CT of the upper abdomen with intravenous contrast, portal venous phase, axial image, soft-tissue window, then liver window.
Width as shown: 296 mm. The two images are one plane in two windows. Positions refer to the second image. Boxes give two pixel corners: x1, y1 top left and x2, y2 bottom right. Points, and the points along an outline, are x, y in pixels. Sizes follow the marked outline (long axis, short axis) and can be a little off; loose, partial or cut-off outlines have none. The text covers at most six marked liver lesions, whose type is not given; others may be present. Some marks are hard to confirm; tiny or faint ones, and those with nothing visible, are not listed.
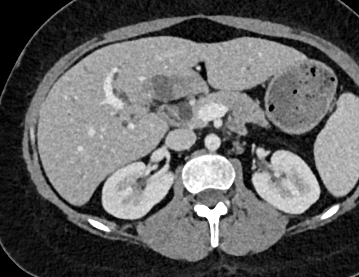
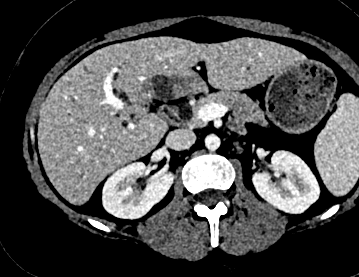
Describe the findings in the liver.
There is a hypoattenuating lesion in the liver, subcapsular, measuring about 4.7 x 2.1 cm.
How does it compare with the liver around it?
It is hypoattenuating to the liver parenchyma by about 40 HU (50 versus 90 HU). It enhances only in part, measuring from about 20 to 85 HU.
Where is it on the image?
Location on the image: x1=143 y1=75 x2=199 y2=99.